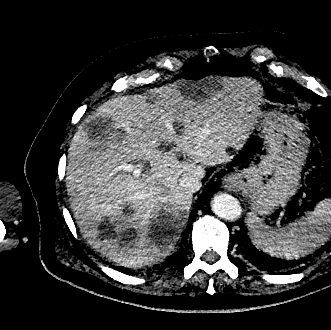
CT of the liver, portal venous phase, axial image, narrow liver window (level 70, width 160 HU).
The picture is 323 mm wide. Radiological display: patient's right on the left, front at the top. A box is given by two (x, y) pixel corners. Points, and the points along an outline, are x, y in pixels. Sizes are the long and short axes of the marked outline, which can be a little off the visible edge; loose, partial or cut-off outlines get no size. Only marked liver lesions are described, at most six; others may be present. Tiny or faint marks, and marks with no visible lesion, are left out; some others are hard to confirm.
Description: There are seven marked areas on this slice; they are parts of six liver lesions. (1a) 4.6 x 3.6 cm poorly enhancing, hypoattenuating part mostly in the right hepatic lobe, outline (159, 203) (166, 204) (172, 211) (175, 212) (183, 211) (186, 214) (186, 217) (182, 225) (179, 236) (172, 243) (163, 248) (160, 248) (151, 244) (146, 238) (146, 226) (150, 217) (155, 210) (155, 208). (1b) Poorly enhancing, hypoattenuating part in the right lobe, toward the back, at (118, 230). (2) Hypoattenuating lesion, in the left liver lobe, at (202, 86). (3) Hypoattenuating, poorly enhancing lesion, in the right hepatic lobe, at (100, 130). (4) Ovoid hypoattenuating focal lesion, 1.4 x 1.0 cm, in the liver, outline (176, 121) (179, 122) (183, 126) (183, 131) (181, 134) (176, 133) (174, 130) (173, 123). (5) Hypoattenuating lesion, 1.1 x 0.9 cm, in the liver, outline (148, 95) (156, 96) (156, 100) (154, 103) (150, 103) (146, 100). Part 1a's attenuation is about 40 HU; the adjacent liver is about 85 HU.
Impression: Multiple liver lesions in both lobes. All are hypoattenuating to the liver.